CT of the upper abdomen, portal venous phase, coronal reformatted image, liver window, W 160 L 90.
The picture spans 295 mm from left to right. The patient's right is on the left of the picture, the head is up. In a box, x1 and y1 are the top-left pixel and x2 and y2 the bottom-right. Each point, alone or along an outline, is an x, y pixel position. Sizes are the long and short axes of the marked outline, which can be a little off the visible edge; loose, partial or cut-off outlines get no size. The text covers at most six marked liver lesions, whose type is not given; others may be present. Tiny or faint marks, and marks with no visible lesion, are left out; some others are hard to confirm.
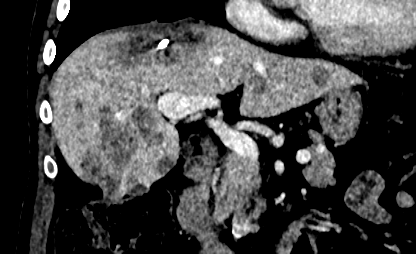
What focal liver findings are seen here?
There are six marked areas on this plane; they are parts of four liver lesions. (1a) Large lobulated hypoattenuating part, in the right lobe, subcapsular, at (112, 161). (2) Large hypoattenuating mass lesion, in the liver, subcapsular, at (149, 44). (3) 15 x 13 mm hypoattenuating lesion in the liver, outline 255,75 262,76 266,82 266,89 260,95 252,94 249,88 249,80 252,76. (4) 15 x 12 mm round hypoattenuating lesion in the left hepatic lobe, outline 316,66 322,66 328,72 328,78 323,85 316,84 312,78 311,73. (1b) 14 x 11 mm hypoattenuating, poorly enhancing part in the liver, outline 160,157 169,157 174,162 172,167 162,174 156,170 156,162. (1c) 5 mm hypoattenuating part in the right liver lobe, within x1=77 y1=103 x2=82 y2=109.
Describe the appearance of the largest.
Part 1a measures about 80 HU against about 105 HU in the liver around it. It enhances unevenly, from about 50 to 110 HU. It may consist of adjoining lesions.